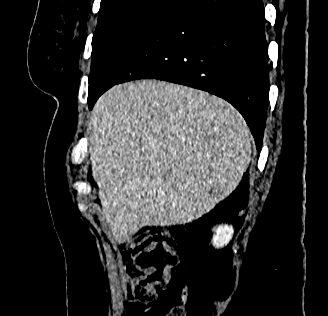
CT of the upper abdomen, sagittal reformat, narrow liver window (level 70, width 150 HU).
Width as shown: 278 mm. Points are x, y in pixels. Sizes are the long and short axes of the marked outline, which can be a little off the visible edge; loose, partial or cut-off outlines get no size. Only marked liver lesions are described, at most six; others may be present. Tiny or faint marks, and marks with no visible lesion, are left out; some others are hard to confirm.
A round mildly hypoattenuating focal lesion is seen in the right lobe, posteriorly; it measures about 12 by 10 mm on this plane. It is hypoattenuating to the liver parenchyma by about 15 HU (70 versus 85 HU). It lies at (215, 192).